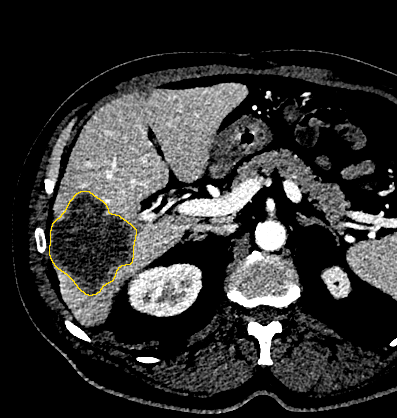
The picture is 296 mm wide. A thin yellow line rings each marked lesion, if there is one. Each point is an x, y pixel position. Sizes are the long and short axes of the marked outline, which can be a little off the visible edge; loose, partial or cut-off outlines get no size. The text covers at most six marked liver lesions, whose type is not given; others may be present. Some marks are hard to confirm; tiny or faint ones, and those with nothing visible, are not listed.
CT of the liver, transverse slice, liver window, W 150 L 90.
This slice shows a hypoattenuating lesion in the right hepatic lobe, about 77 by 64 mm. It measures about 35 HU against about 100 HU in the liver around it.